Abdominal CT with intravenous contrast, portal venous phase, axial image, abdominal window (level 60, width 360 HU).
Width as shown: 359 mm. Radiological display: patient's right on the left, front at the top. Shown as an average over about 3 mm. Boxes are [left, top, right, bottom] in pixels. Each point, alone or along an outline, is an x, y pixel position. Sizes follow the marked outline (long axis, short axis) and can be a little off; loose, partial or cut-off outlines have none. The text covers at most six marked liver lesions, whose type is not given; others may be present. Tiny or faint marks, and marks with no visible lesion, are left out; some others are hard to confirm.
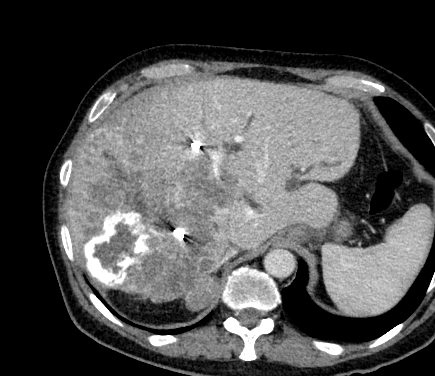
On this image: This slice shows a large heterogeneous lesion mostly in the right hepatic lobe. It could be a cluster of lesions or two adjacent lesions that have merged. It contains markedly hyperattenuating material (over 300 HU) at (94, 266). It lies at (130, 242).
Impression: Large heterogeneous lesion mostly in the right hepatic lobe.